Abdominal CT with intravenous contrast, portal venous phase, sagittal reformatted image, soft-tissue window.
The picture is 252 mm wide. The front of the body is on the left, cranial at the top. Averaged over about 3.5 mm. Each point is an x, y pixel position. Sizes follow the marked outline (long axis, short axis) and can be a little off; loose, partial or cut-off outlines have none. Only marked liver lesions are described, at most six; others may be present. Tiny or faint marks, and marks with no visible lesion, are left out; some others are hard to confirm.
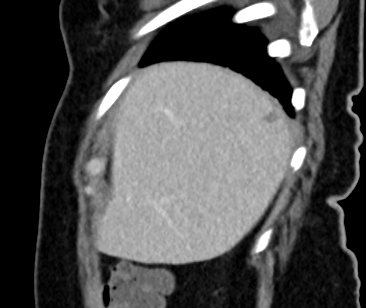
{"findings": "Hypoattenuating focal lesion in the right liver lobe, posteriorly, about 11 by 8 mm.", "appearance": "It is hypoattenuating to the liver parenchyma by about 55 HU (65 versus 120 HU).", "position": "(270, 117).", "impression": "Hypoattenuating focal lesion in the right liver lobe, up to 1.1 cm here."}